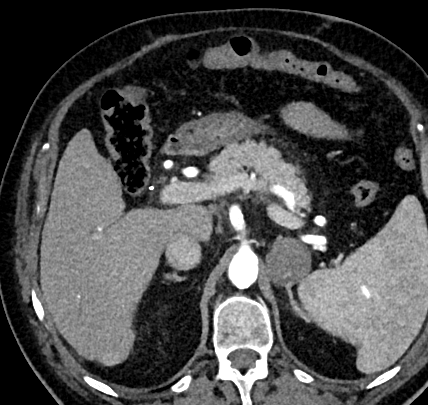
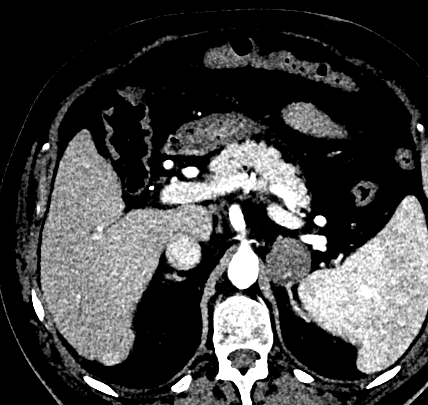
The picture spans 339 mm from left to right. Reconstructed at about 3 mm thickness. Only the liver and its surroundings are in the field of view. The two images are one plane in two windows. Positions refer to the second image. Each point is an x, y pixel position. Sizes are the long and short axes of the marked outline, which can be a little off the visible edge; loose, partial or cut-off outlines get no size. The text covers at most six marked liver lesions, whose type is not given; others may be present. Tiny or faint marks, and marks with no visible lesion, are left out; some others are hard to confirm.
Liver CT, axial image, soft-tissue window, then liver window.
There is an oval hyperattenuating lesion in the right liver lobe, toward the back, subcapsular, measuring about 13 x 8 mm. It is hyperattenuating to the liver parenchyma by about 25 HU (95 versus 70 HU). It lies at (110, 359).